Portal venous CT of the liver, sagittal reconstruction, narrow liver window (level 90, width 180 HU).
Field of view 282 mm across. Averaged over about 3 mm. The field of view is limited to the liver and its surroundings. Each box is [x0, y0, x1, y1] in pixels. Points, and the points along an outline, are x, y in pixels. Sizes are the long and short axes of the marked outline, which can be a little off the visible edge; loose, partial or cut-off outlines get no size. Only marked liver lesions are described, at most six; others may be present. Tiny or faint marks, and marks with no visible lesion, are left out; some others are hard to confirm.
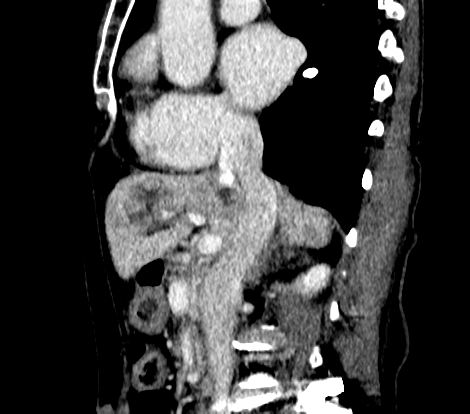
Three focal liver lesions are marked on this plane. (1) Hypoattenuating lesion, 34 x 33 mm, in the liver, outline 144,175 159,175 174,190 172,209 166,213 165,221 162,226 157,229 139,226 138,224 128,221 122,211 122,188 124,183 129,182 130,180 137,180. (2) Hypoattenuating lesion in the liver, at (313, 231). This plane passes near its edge. (3) Hypoattenuating lesion, in the liver, at (225, 195). This plane passes near its edge. Lesion 1's attenuation is about 85 HU; the adjacent liver is about 110 HU. It shows heterogeneous contrast enhancement, from about 45 to 110 HU.